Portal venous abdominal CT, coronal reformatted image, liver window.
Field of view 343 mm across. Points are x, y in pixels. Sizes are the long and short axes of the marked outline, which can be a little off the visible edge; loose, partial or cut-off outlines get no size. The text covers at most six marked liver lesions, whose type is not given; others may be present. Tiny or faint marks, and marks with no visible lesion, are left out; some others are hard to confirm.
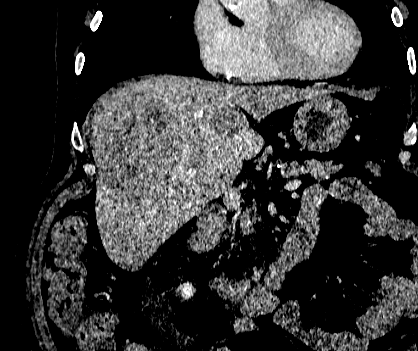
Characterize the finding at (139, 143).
Large slightly hypoattenuating lesion mostly in the right hepatic lobe. It measures about 75 HU against about 85 HU in the liver around it.
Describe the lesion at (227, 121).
Rounded hypoattenuating focal lesion in the left hepatic lobe, about 2.7 x 2.6 cm. It measures about 70 HU against about 90 HU in the liver around it.